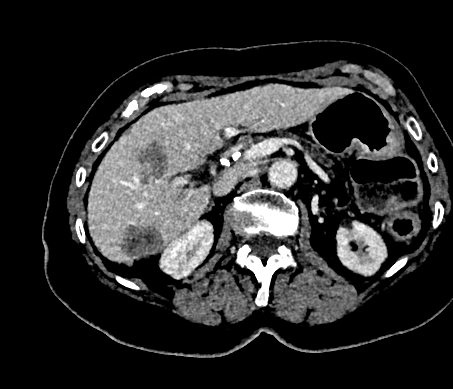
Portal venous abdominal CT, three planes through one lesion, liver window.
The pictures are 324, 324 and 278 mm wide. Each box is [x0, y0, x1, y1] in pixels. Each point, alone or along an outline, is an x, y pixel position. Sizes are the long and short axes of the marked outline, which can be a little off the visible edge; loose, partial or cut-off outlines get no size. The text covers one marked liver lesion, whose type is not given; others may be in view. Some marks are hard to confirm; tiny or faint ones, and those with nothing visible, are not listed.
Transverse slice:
An ovoid hypoattenuating, poorly enhancing mass is seen in the right lobe; it measures about 3.1 x 2.2 cm on this slice. Its attenuation is about 55 HU; the adjacent liver is about 105 HU. Its bounding box is [121, 226, 162, 255].
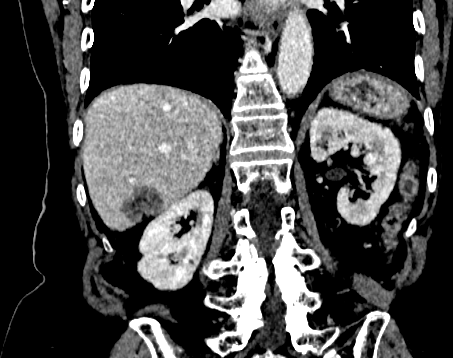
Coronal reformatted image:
3.1 x 2.3 cm. It lies within [121, 186, 162, 220].
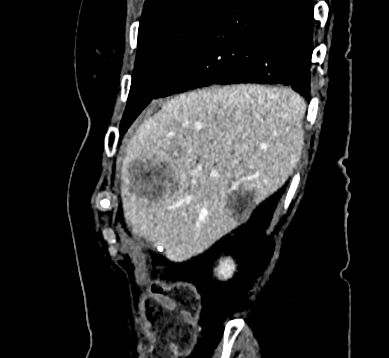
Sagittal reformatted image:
2.6 x 2.2 cm. It lies within [226, 189, 255, 220].
Summary: The lesion is 3.1 x 2.4 x 2.6 cm in extent (transverse x anteroposterior x craniocaudal), about 9.2 mL.